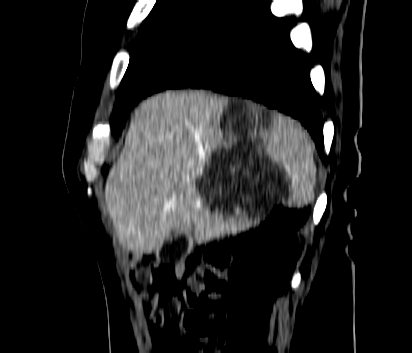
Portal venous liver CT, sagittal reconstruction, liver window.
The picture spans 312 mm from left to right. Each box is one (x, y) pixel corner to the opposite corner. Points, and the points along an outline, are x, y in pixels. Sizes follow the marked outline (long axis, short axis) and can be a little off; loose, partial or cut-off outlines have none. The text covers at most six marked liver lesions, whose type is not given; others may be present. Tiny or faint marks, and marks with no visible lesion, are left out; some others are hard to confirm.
Findings: Large lobulated hypoattenuating mass lesion in the right lobe. Its attenuation is about 30 HU; the adjacent liver is about 85 HU. It may consist of adjoining lesions. Location on the image: (240, 181).
IMPRESSION: Large lobulated hypoattenuating mass lesion in the right lobe on this plane.